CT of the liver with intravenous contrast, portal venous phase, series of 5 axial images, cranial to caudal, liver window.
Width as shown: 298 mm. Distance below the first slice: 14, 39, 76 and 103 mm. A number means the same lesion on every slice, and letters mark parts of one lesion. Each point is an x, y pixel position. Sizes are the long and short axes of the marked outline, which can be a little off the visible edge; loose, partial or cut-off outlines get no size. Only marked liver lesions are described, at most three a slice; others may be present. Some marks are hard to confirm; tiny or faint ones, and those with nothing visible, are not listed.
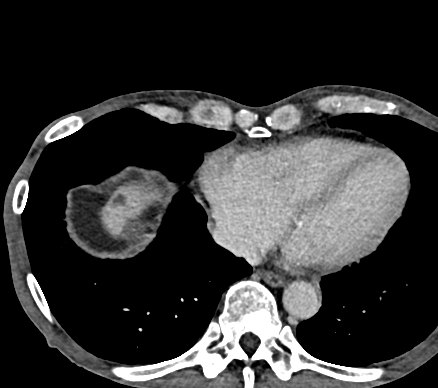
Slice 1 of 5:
This slice shows two marked areas that join into one lesion outside it. (1a) Hypoattenuating, poorly enhancing part in the right liver lobe, at (132, 228). This slice passes near its upper end. (1b) Poorly enhancing, hypoattenuating part, in the right hepatic lobe, at (115, 199). It is larger on the slices below. Part 1a's attenuation is about 55 HU; the adjacent liver is about 95 HU.
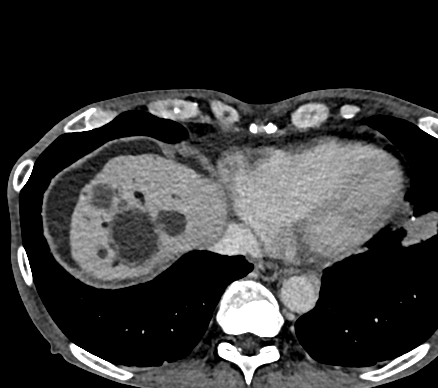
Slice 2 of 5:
(1) There is a large hypoattenuating mass lesion mainly in the right lobe. It measures about 35 HU against about 95 HU in the liver around it. It is partially enhancing, ranging from about 20 to 75 HU. Position: (134, 234).
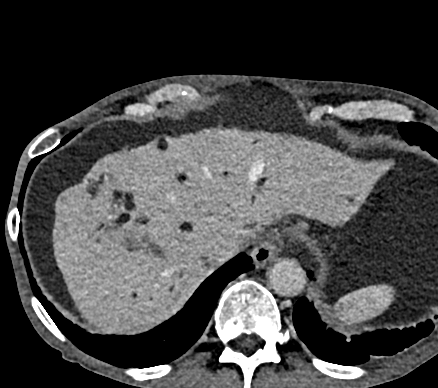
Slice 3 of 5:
Two focal liver lesions are marked on this slice. (1) Hypoattenuating lesion, in the right hepatic lobe, at (143, 243). This slice passes near its lower end. (2) Hypoattenuating lesion, in the right liver lobe, at (93, 188). Lesion 1 measures about 65 HU against about 95 HU in the liver around it.
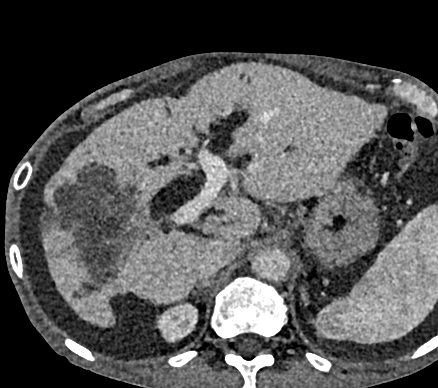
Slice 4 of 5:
(3) Large hypoattenuating, poorly enhancing mass in the right lobe. It is hypoattenuating to the liver parenchyma by about 45 HU (50 versus 95 HU). It may consist of adjoining lesions. Position: (104, 221).
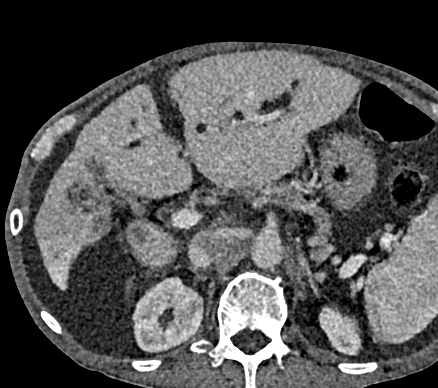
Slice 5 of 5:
This slice shows three marked areas, which belong to two liver lesions. (3a) Lobulated hypoattenuating part, in the right lobe, at (89, 200). This slice passes near its lower end. (3b) Round hypoattenuating part in the right hepatic lobe, at (137, 235). This slice passes near its lower end. (4) 15 x 10 mm hypoattenuating, poorly enhancing lesion in the right liver lobe, at (96, 168). Part 3a is hypoattenuating to the liver parenchyma by about 25 HU (65 versus 90 HU). It enhances only in part, measuring from about 35 to 90 HU.
Summary: The scan holds four marked liver lesions in the right lobe.